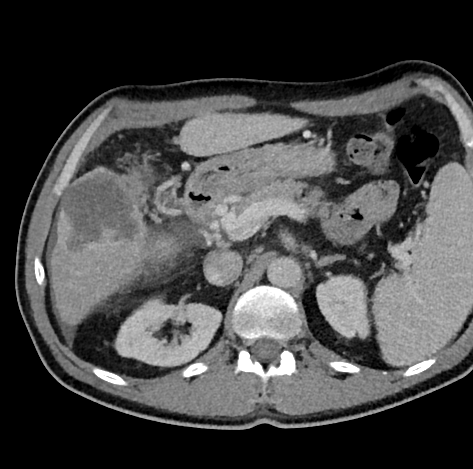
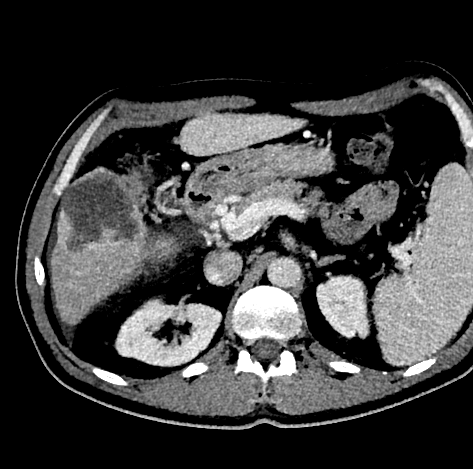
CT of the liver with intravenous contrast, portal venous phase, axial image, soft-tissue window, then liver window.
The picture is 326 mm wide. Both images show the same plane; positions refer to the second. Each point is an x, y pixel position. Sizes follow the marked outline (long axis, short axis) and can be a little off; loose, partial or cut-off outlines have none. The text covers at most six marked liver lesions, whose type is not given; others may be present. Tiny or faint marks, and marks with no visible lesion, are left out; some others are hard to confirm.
Findings: A large hypoattenuating lesion is seen in the right hepatic lobe. This slice passes near its lower end. Its attenuation is about 30 HU; the adjacent liver is about 75 HU. It lies at (100, 205).
Impression: Large hypoattenuating lesion in the right hepatic lobe on this slice.